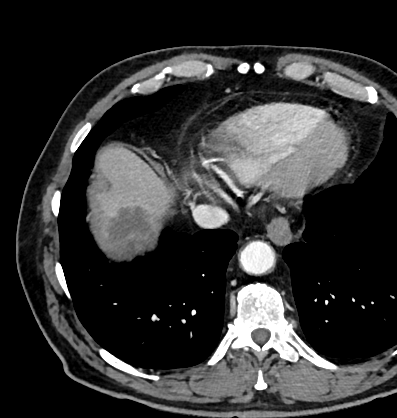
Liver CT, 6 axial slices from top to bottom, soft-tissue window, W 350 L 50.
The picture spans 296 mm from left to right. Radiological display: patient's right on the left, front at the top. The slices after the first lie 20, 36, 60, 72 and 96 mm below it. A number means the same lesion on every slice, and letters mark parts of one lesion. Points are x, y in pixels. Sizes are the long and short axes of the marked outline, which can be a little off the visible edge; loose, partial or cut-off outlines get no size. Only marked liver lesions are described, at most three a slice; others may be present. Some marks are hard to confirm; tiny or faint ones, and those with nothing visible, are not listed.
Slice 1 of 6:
(1) There is a hypoattenuating lesion in the right liver lobe, subcapsular. Its attenuation is about 30 HU; the adjacent liver is about 95 HU. It lies at (131, 231).
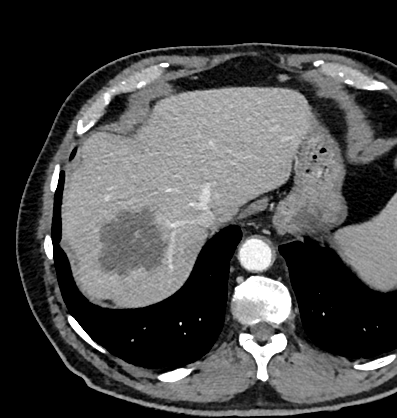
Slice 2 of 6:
(1) A hypoattenuating mass lesion is seen in the right liver lobe; it measures about 58 x 52 mm on this slice. It measures about 30 HU against about 95 HU in the liver around it.
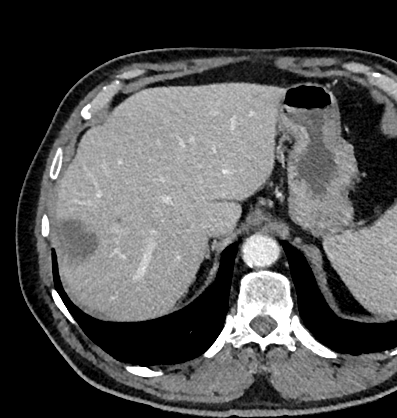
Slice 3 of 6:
(2) Hypoattenuating lesion in the right liver lobe. This slice passes near its upper end. It measures about 35 HU against about 90 HU in the liver around it. It lies at (76, 243).
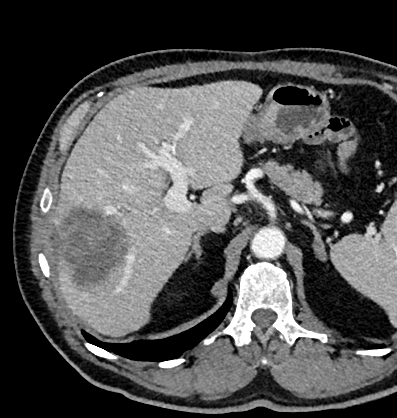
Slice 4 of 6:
(2) Large hypoattenuating lesion in the right lobe. Its attenuation is about 35 HU; the adjacent liver is about 100 HU. Location on the image: (90, 245).
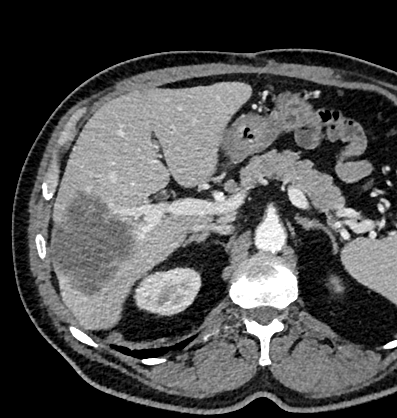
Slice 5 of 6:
(2) There is a hypoattenuating lesion in the right hepatic lobe, measuring about 78 x 64 mm. Its attenuation is about 35 HU; the adjacent liver is about 100 HU.
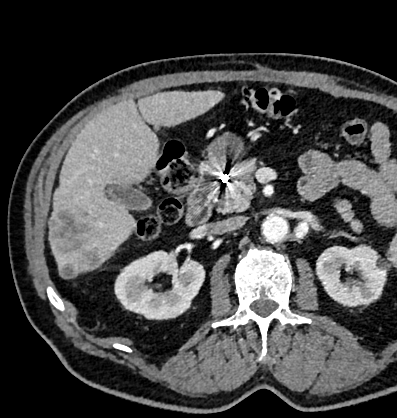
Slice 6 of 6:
This slice shows three marked areas that join into one lesion outside it. (2a) Lobulated hypoattenuating part, in the right liver lobe, at (67, 227). It is larger on the slices above. (2b) Rounded hypoattenuating part, in the right hepatic lobe, at (92, 258). It is larger on the slices above. (2c) Round hypoattenuating part, in the right lobe, posteriorly, at (68, 270). This slice passes near its lower end. Part 2a's attenuation is about 60 HU; the adjacent liver is about 100 HU. Its outline is notched, as when neighboring lesions touch.
Impression: Marked liver lesions in the right lobe; areas that are separate on one slice join above or below it.